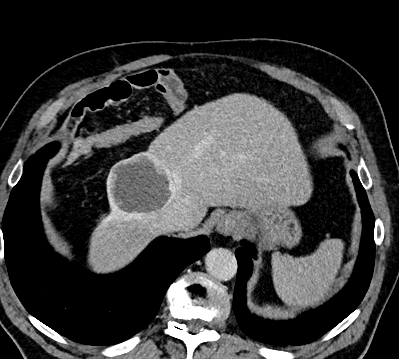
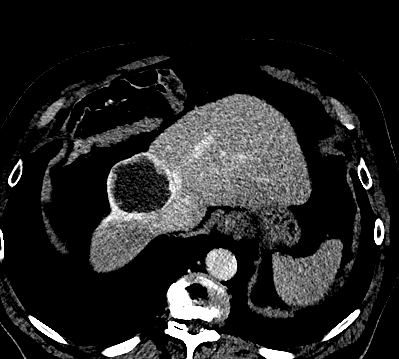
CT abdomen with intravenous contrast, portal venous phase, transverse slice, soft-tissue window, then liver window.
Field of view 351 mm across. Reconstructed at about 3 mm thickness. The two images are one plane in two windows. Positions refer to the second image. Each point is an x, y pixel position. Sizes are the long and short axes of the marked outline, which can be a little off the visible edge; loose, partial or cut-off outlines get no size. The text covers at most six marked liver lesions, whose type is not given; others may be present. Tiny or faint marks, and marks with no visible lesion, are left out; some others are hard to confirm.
On this image: A hypoattenuating lesion is seen in the liver; it measures about 55 by 50 mm on this slice. It measures about 35 HU against about 125 HU in the liver around it. It is well circumscribed.
Conclusion: Hypoattenuating lesion in the liver, 5.5 cm on this slice.